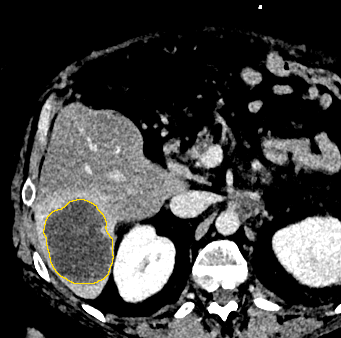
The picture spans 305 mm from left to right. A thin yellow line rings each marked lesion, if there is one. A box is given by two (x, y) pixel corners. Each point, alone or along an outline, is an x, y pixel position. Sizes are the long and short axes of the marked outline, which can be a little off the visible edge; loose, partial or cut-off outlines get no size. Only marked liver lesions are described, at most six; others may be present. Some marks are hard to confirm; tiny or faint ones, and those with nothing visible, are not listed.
Liver CT, axial image, narrow liver window (level 50, width 180 HU).
This slice shows a hypoattenuating lesion in the right liver lobe, about 75 x 57 mm. It measures about 20 HU against about 80 HU in the liver around it.